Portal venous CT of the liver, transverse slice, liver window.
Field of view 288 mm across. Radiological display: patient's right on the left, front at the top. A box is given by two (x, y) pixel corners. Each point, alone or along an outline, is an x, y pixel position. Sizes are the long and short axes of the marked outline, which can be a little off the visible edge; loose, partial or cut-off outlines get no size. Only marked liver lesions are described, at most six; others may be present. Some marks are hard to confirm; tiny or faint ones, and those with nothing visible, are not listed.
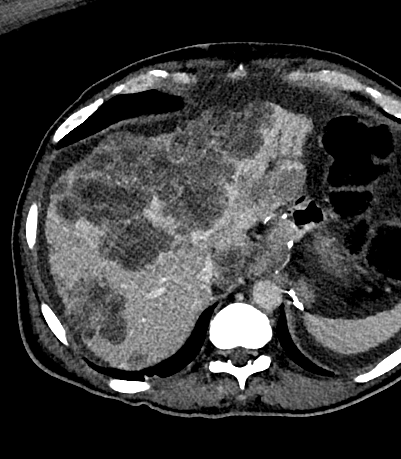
FINDINGS: There are four marked areas on this slice; they are parts of three liver lesions. (1a) Large hypoattenuating part in the liver, at (193, 181). (2) 54 x 44 mm hypoattenuating, poorly enhancing mass lesion in the right liver lobe, toward the back, within (66, 279)-(126, 343). (1b) 29 x 21 mm oval poorly enhancing, hypoattenuating part in the liver, within (214, 248)-(242, 285). (3) 13 x 11 mm round hypoattenuating focal lesion in the right liver lobe, posteriorly, abutting the liver capsule, within (129, 353)-(146, 367). Part 1a's attenuation is about 55 HU; the adjacent liver is about 105 HU. It enhances only in part, measuring from about 30 to 90 HU. Its outline is notched, as when neighboring lesions touch.
Conclusion: Multiple liver lesions in both lobes. All are hypoattenuating to the liver.